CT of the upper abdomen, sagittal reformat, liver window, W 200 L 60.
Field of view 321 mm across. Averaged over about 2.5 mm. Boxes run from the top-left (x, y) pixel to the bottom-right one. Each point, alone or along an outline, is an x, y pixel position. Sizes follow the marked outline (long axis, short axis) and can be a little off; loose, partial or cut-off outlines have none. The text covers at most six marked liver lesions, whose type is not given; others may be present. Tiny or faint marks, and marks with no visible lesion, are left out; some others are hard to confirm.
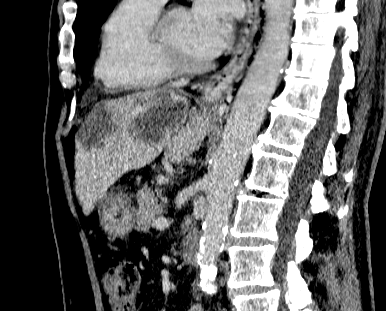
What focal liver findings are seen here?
One marked liver lesion appears as two separate parts on this plane. (1a) Hypoattenuating part, 50 by 42 mm, in the left liver lobe, outline 156,90 169,91 175,100 184,103 186,113 183,123 174,131 169,132 160,141 156,143 146,143 139,140 135,136 131,130 131,125 133,119 142,108 136,101 137,97 152,94. (1b) Hypoattenuating part in the left hepatic lobe, subcapsular, at (97, 123).
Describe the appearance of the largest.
Part 1a's attenuation is about 35 HU; the adjacent liver is about 80 HU.